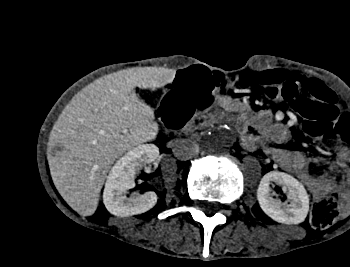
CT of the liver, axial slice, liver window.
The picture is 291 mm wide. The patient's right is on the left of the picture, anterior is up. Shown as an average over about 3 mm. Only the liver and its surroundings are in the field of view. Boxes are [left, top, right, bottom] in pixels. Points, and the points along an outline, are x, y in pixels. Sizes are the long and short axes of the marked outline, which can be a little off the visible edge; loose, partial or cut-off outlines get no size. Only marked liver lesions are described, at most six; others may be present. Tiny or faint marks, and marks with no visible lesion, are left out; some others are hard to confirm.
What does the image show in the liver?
There is an ovoid hypoattenuating focal lesion in the right lobe. This slice passes near its lower end.
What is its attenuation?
It measures about 70 HU against about 95 HU in the liver around it.
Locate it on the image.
Location on the image: (56, 149).